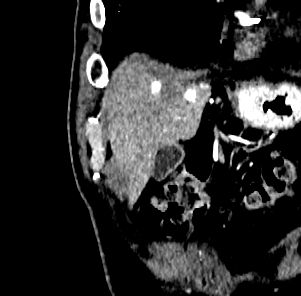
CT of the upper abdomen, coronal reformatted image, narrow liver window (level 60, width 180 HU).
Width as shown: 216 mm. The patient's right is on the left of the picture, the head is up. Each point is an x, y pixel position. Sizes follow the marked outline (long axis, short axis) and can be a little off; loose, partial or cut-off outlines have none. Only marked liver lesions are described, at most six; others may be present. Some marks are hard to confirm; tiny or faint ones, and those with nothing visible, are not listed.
FINDINGS: This plane shows at least two marked liver lesions. (1) 10 x 9 mm rounded hyperattenuating focal lesion in the liver, at (157, 86). (2) 10 x 8 mm markedly hyperattenuating lesion in the left lobe, at (190, 95).
Summary: Multiple liver lesions, up to 1.0 cm here.